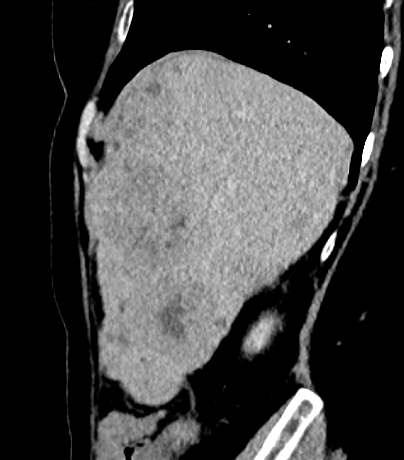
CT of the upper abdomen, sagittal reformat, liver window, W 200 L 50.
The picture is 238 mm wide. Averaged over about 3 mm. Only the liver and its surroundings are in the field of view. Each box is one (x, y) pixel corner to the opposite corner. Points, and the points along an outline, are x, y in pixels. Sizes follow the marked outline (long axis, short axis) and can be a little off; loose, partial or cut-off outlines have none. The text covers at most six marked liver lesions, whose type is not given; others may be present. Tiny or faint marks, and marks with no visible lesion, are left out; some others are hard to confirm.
{"findings": "This plane shows at least three marked areas, which belong to at least two liver lesions. (1a) Large heterogeneous part in the right liver lobe, at (150, 232). (1b) Slightly hypoattenuating part, in the right lobe, at (186, 319). (2) 13 by 9 mm ovoid hypoattenuating lesion in the right liver lobe, toward the front, within (108, 330) to (129, 344).", "impression": "Multiple liver lesions in the right lobe."}